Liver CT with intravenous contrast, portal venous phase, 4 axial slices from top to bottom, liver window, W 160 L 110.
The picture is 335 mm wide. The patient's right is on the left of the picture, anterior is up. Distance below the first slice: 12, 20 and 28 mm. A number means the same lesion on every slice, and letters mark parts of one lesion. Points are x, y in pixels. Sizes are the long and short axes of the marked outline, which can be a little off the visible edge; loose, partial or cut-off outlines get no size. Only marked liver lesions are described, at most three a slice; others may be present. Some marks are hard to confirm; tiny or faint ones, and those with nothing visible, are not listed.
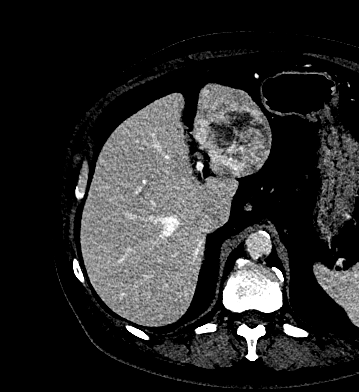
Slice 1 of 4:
(1) A large hypoattenuating lesion is seen in the left lobe, subcapsular. Its attenuation is about 95 HU; the adjacent liver is about 125 HU. It enhances unevenly, from about 50 to 130 HU. Position: (247, 140).
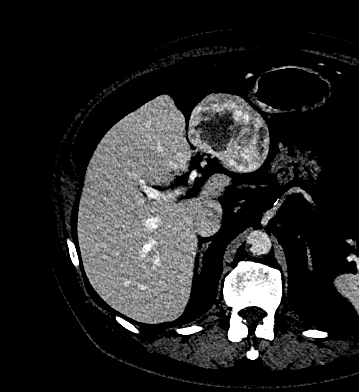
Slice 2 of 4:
(1) A large hypoattenuating mass lesion is seen mainly in the left lobe, abutting the liver capsule. Its attenuation is about 85 HU; the adjacent liver is about 120 HU. It shows heterogeneous contrast enhancement, from about 45 to 140 HU. It lies at (220, 130).
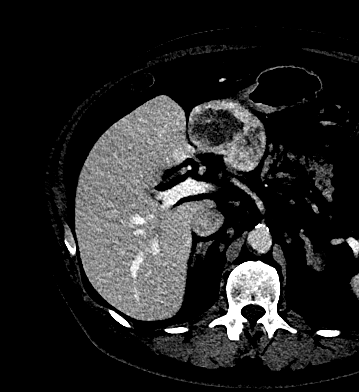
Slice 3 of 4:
(1) This slice shows a lobulated hypoattenuating mass lesion mainly in the left lobe, subcapsular, about 7.5 x 4.0 cm overall. It measures about 65 HU against about 120 HU in the liver around it. It enhances unevenly, from about 40 to 125 HU.
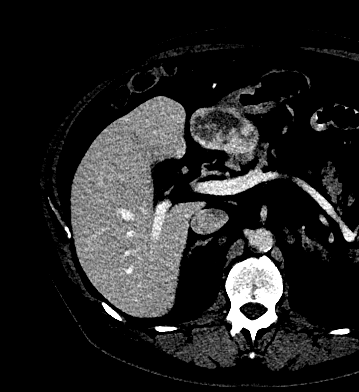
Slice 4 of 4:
(1) A large hypoattenuating lesion is seen mainly in the left lobe. Its attenuation is about 70 HU; the adjacent liver is about 120 HU. It enhances unevenly, from about 45 to 110 HU. It lies at (216, 125).
Impression: One liver lesion is marked in the scan in the left lobe.